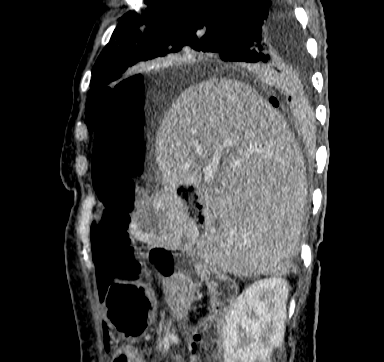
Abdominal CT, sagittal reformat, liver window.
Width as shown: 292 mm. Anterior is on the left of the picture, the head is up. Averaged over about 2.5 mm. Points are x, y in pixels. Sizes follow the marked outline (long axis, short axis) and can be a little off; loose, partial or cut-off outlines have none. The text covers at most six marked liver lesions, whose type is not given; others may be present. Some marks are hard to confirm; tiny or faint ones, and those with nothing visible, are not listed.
- Findings: A hypoattenuating lesion is seen in the right lobe.
- Appearance: It is hypoattenuating to the liver parenchyma by about 20 HU (45 versus 65 HU).
- Position: It lies at (150, 219).
- Impression: Hypoattenuating lesion in the right lobe on this plane.